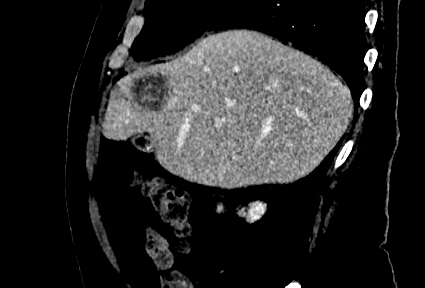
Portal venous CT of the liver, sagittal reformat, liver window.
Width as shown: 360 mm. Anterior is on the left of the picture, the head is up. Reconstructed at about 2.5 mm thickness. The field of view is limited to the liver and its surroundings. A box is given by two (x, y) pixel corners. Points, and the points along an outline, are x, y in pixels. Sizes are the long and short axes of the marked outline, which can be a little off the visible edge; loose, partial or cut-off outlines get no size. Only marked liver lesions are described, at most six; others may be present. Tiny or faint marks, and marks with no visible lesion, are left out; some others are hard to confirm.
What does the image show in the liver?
A poorly enhancing, hypoattenuating mass lesion is seen mainly in the right lobe; it measures about 36 x 35 mm on this plane.
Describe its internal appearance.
Its attenuation is about 60 HU; the adjacent liver is about 110 HU.
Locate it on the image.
Its outline runs through (154, 72) (158, 72) (162, 74) (166, 78) (167, 85) (167, 96) (161, 109) (157, 111) (143, 109) (140, 106) (133, 103) (132, 94) (130, 90) (131, 81) (133, 78) (138, 77) (144, 73).